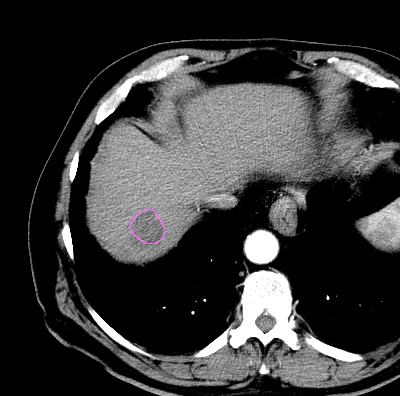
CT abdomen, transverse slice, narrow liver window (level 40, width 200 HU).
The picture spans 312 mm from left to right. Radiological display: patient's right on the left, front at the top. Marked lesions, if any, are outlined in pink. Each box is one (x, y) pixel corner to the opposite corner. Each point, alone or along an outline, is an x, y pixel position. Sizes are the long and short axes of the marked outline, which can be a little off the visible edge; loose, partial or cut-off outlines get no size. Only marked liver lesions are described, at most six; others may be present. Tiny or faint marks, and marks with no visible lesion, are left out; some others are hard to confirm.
Description: Round mildly hypoattenuating focal lesion in the right lobe, about 26 by 26 mm. It is hypoattenuating to the liver parenchyma by about 15 HU (40 versus 55 HU).
IMPRESSION: Round mildly hypoattenuating focal lesion in the right lobe, 2.6 cm on this slice.